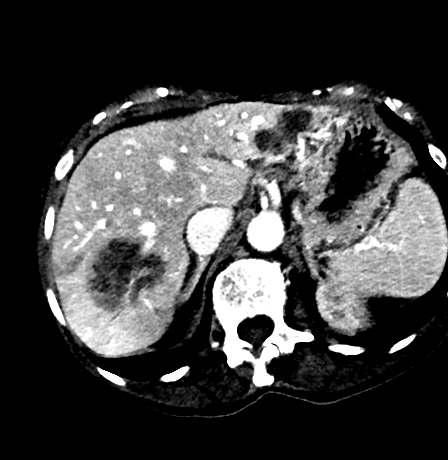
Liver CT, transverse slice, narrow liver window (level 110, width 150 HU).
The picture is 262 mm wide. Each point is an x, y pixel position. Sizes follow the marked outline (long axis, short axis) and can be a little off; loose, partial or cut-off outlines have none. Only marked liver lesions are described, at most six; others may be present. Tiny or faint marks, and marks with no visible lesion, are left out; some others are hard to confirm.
Two marked liver lesions are seen on this slice. (1) 47 x 37 mm hypoattenuating lesion in the right lobe, at (121, 270). (2) Hypoattenuating lesion, 37 x 20 mm, in the left liver lobe, at (290, 126). Lesion 1 measures about 70 HU against about 140 HU in the liver around it. It is heterogeneous, ranging from about 45 to 110 HU.